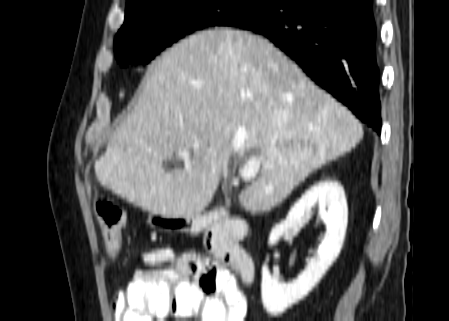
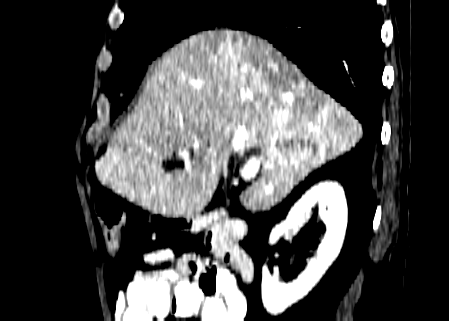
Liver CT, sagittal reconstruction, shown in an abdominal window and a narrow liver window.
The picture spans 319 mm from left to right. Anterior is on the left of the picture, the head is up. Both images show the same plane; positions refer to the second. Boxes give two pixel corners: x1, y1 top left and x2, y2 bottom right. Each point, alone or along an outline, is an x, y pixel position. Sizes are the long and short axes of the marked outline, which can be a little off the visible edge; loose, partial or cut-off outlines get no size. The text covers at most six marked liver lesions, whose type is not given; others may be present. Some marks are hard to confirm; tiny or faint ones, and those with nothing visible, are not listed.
{"findings": "Hypoattenuating lesion in the right hepatic lobe, about 29 x 12 mm overall.", "appearance": "Its attenuation is about 125 HU; the adjacent liver is about 155 HU. Its outline is notched, as when neighboring lesions touch.", "position": "It lies within x1=276 y1=135 x2=316 y2=155.", "impression": "Hypoattenuating lesion in the right hepatic lobe, up to 2.9 cm here."}